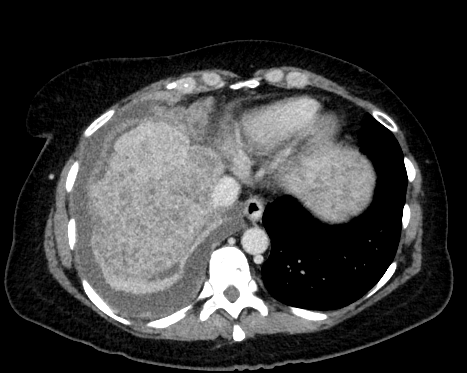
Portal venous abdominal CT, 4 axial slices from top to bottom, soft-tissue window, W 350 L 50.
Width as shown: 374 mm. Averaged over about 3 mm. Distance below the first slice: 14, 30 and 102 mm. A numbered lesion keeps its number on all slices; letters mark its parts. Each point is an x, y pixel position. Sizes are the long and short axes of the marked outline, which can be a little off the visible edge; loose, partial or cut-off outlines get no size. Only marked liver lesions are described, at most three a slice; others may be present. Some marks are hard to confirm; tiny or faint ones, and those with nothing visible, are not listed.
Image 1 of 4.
One marked liver lesion appears as at least two separate parts on this slice. (1a) Large lobulated mildly hypoattenuating part, mainly in the right lobe, at (182, 193). (1b) Hypoattenuating part in the right lobe, at (121, 177). Part 1a's attenuation is about 95 HU; the adjacent liver is about 105 HU. Its outline is notched, as when neighboring lesions touch.
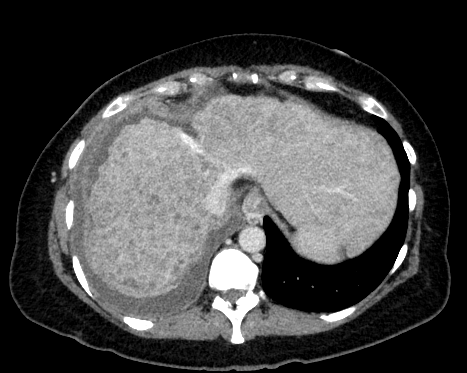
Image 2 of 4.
This slice shows at least three marked liver lesions. (1) Large heterogeneously enhancing lesion, mostly in the right hepatic lobe, at (149, 251). (2) Mildly hypoattenuating mass lesion, in the left liver lobe, at (221, 113). (3) Hypoattenuating lesion, in the liver, at (148, 164). It is larger on the slices below.
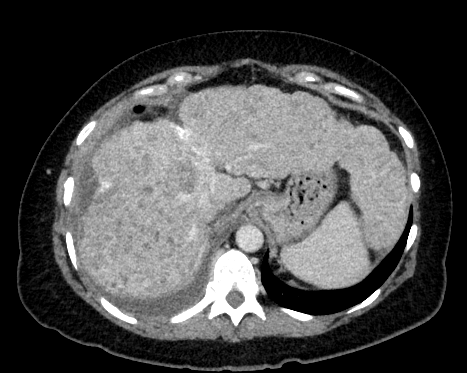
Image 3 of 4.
This slice shows at least six marked areas, which belong to at least four liver lesions. (1a) Hypoattenuating part, in the liver, at (183, 176). (4) Hypoattenuating lesion, in the left hepatic lobe, at (197, 112). (1b) Hypoattenuating part, 9 mm, in the right hepatic lobe, at (147, 190). Part 1a's attenuation is about 90 HU; the adjacent liver is about 120 HU.
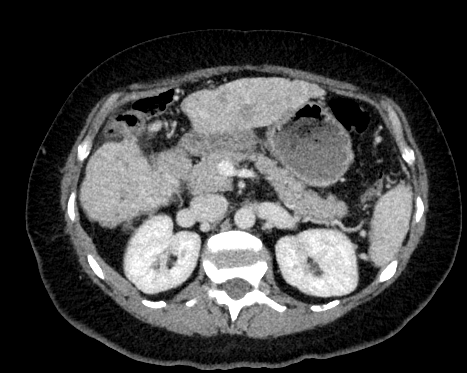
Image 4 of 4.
(5) There is a hypoattenuating focal lesion in the left liver lobe, measuring about 14 by 12 mm. Its attenuation is about 80 HU; the adjacent liver is about 115 HU. Position: (247, 112).
IMPRESSION: Six marked liver lesions are seen on these slices in both lobes.